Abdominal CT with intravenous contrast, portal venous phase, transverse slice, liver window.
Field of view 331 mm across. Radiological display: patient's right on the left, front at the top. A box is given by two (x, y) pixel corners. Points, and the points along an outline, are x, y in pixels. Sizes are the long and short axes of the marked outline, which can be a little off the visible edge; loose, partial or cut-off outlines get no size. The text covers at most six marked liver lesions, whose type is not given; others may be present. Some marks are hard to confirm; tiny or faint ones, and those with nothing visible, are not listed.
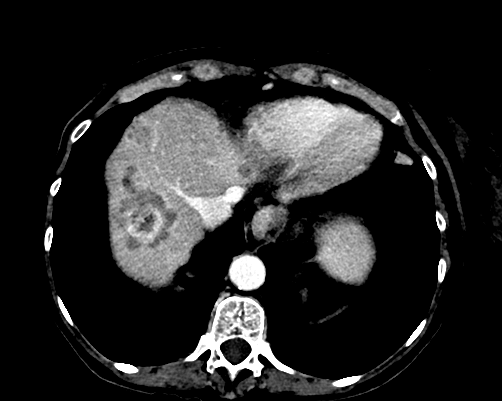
- Findings: This slice shows three marked areas, which belong to two liver lesions. (1a) Heterogeneously enhancing part, 54 by 38 mm overall, mostly in the right hepatic lobe, within (114, 168)-(175, 249). (2) Hypoattenuating lesion, in the left hepatic lobe, at (259, 154). This slice passes near its upper end. (1b) 12 by 9 mm oval slightly hypoattenuating part in the liver, within (131, 128)-(148, 140).
- Appearance: Part 1a ranges from about 70 to 155 HU. Its outline is notched, as when neighboring lesions touch.
- Impression: Multiple liver lesions in both lobes.